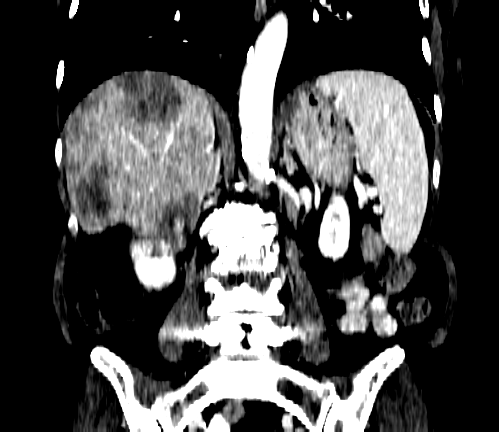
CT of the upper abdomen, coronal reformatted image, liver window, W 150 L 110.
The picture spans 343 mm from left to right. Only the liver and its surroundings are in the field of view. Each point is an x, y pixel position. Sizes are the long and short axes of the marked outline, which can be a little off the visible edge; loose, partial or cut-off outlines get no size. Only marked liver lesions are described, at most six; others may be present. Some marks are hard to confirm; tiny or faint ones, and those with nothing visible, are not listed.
- Findings: This plane shows at least three marked areas, which belong to at least two liver lesions. (1a) Hypoattenuating part in the right liver lobe, abutting the liver capsule, at (146, 96). Only its margin lies in this plane. (1b) Hypoattenuating part, mainly in the right lobe, subcapsular, at (175, 223). This plane passes near its edge. (2) Hypoattenuating mass lesion, 42 x 26 mm, in the right lobe, at (92, 193).
- Appearance: Part 1a measures about 85 HU against about 130 HU in the liver around it.
- Impression: Multiple liver lesions in the right lobe. All are hypoattenuating to the liver.